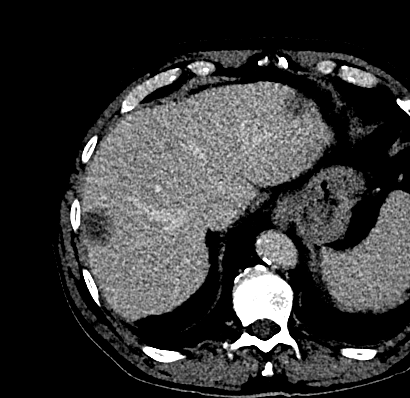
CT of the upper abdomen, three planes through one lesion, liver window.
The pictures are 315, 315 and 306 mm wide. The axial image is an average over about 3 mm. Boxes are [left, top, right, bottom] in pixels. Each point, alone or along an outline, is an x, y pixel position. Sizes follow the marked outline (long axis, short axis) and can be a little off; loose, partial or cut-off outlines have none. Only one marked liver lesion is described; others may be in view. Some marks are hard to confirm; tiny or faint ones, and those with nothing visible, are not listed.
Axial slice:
Hypoattenuating mass in the right hepatic lobe, about 30 x 25 mm. It is hypoattenuating to the liver parenchyma by about 45 HU (40 versus 85 HU). Location on the image: [82, 208, 113, 245].
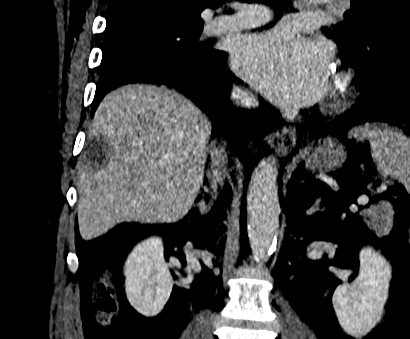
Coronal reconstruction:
31 x 24 mm. Its bounding box is [81, 134, 114, 172].
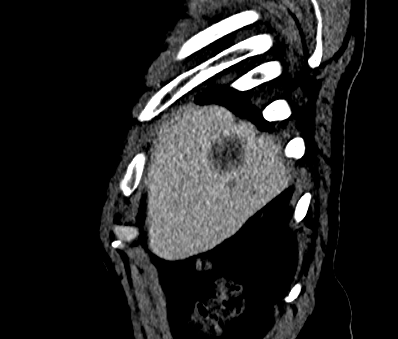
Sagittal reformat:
32 x 28 mm. Its bounding box is [208, 134, 244, 172].
Conclusion: The lesion has a longest axial diameter of 30 mm over all slices, spans 31 mm from top to bottom and holds about 11 mL.